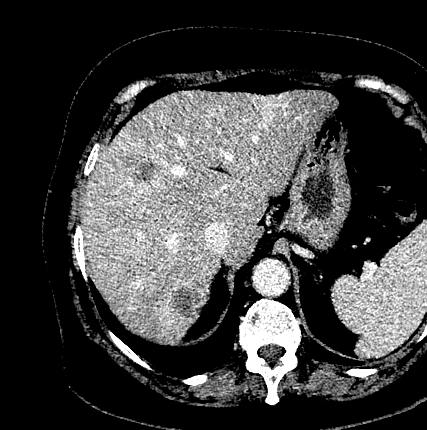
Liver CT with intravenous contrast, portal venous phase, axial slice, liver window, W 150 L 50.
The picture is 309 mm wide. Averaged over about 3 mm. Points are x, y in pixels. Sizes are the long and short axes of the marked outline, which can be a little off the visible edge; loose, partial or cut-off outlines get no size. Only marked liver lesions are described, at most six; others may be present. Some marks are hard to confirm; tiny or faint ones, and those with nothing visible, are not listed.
FINDINGS: Two focal liver lesions are marked on this slice. (1) 2.3 x 2.1 cm round poorly enhancing, hypoattenuating lesion in the right lobe, posteriorly, at (186, 301). (2) Poorly enhancing, hypoattenuating lesion, mostly in the right hepatic lobe, at (143, 171). Lesion 1's attenuation is about 45 HU; the adjacent liver is about 75 HU.
Impression: Multiple liver lesions in the right lobe.